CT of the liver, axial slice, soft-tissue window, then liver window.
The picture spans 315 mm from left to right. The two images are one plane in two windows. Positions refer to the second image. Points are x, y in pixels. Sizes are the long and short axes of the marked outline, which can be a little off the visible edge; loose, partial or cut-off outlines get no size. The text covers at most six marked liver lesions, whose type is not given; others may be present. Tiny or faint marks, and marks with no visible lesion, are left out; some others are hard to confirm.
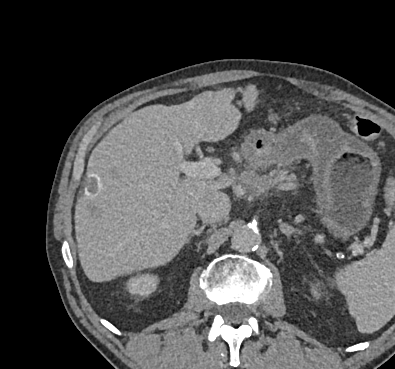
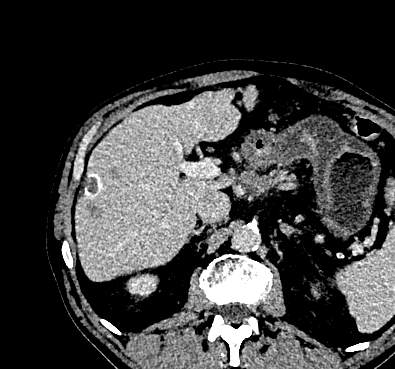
Findings: This slice shows at least two marked liver lesions. (1) 14 x 11 mm round hypoattenuating lesion in the right liver lobe, at (92, 211). (2) Hypoattenuating lesion, in the right hepatic lobe, at (92, 185). Lesion 1 measures about 55 HU against about 75 HU in the liver around it.
IMPRESSION: Multiple liver lesions in the right lobe.